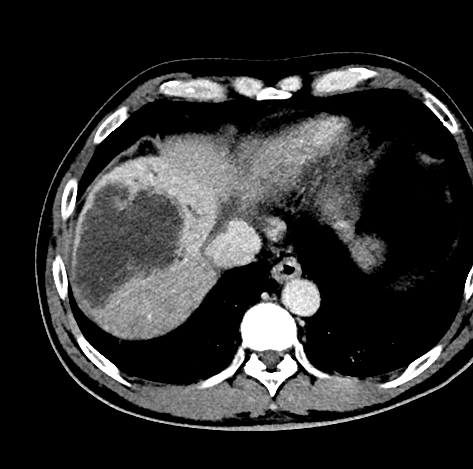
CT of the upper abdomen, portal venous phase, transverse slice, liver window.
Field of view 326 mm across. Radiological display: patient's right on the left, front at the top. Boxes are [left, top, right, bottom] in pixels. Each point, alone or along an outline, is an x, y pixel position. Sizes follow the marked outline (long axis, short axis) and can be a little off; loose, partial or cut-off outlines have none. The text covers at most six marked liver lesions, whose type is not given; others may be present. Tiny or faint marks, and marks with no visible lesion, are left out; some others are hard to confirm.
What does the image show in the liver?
There is a hypoattenuating mass mainly in the right lobe, measuring about 9.5 x 7.2 cm.
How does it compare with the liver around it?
It measures about 25 HU against about 85 HU in the liver around it.
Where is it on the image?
Position: [73, 184, 183, 306].